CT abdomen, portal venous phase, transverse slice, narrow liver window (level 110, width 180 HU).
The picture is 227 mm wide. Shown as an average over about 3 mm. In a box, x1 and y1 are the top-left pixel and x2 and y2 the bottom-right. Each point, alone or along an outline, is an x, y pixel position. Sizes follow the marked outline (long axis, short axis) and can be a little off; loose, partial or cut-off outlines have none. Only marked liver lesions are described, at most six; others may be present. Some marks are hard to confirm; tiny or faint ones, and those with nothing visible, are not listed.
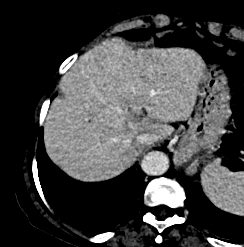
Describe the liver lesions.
This slice shows a hypoattenuating focal lesion in the liver.
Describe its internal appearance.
It is hypoattenuating to the liver parenchyma by about 25 HU (90 versus 115 HU).
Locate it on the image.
It lies at (138, 117).